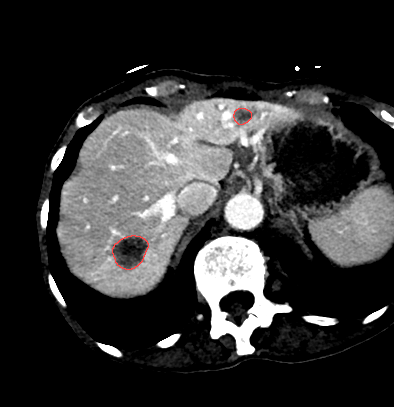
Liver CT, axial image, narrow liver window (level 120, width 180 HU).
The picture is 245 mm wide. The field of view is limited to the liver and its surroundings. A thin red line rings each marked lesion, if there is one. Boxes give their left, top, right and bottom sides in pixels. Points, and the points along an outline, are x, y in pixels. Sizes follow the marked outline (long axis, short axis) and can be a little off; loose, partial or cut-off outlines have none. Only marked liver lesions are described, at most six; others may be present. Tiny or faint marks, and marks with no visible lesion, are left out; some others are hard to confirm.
On this image: This slice shows two marked liver lesions. (1) Hypoattenuating lesion, 2.2 x 1.8 cm, in the right lobe, toward the back, at (129, 252). (2) 1.0 x 0.9 cm round hypoattenuating lesion in the left lobe, at (241, 116). Lesion 1's attenuation is about 60 HU; the adjacent liver is about 145 HU.
Conclusion: Two liver lesions in both lobes, the largest 2.2 cm on this slice.